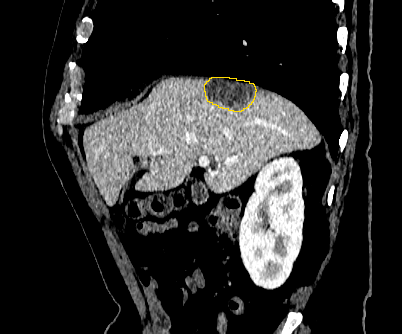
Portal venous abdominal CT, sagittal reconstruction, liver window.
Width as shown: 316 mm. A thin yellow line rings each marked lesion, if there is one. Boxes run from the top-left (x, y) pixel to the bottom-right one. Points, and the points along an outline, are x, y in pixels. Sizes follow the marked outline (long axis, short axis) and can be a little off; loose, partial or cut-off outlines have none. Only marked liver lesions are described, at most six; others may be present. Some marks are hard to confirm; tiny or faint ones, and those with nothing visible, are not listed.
An oval hypoattenuating mass is seen in the right hepatic lobe; it measures about 40 x 24 mm on this plane. Its attenuation is about 40 HU; the adjacent liver is about 110 HU. It is well defined.